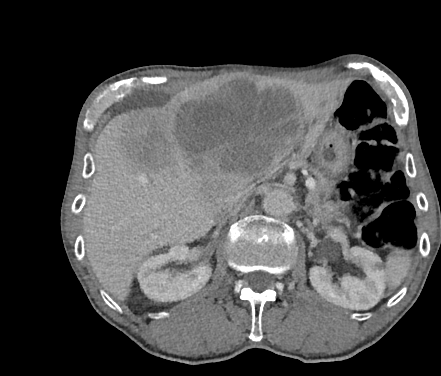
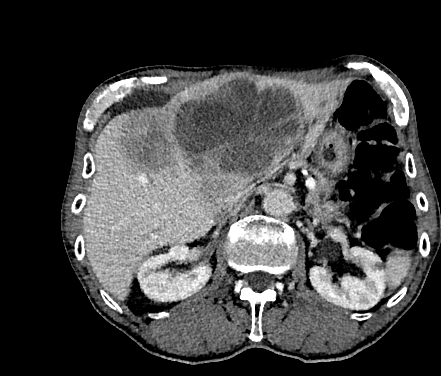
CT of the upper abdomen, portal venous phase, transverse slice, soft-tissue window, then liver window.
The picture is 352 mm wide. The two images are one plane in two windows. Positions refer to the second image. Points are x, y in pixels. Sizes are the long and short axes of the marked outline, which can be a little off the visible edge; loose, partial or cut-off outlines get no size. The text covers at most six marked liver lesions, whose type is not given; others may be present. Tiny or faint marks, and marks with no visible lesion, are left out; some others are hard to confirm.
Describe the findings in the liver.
This slice shows a poorly enhancing, hypoattenuating lesion in the liver, about 14.8 x 8.7 cm overall.
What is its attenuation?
It measures about 45 HU against about 90 HU in the liver around it. Its outline is notched, as when neighboring lesions touch.